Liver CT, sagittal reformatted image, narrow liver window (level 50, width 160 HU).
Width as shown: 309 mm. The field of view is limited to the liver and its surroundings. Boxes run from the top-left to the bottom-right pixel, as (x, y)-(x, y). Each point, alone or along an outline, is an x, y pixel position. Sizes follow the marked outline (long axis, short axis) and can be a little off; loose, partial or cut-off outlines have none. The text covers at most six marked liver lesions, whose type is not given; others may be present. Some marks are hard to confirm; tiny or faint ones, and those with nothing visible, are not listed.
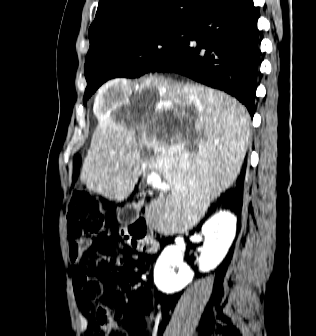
Large hypoattenuating mass in the liver. It is hypoattenuating to the liver parenchyma by about 35 HU (50 versus 85 HU). Its attenuation is heterogeneous, from about 25 to 100 HU. Its outline is notched, as when neighboring lesions touch. It lies at (157, 124).